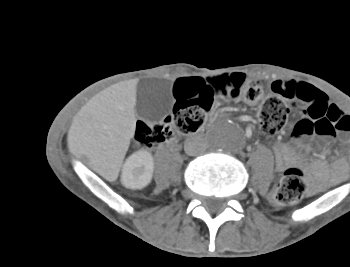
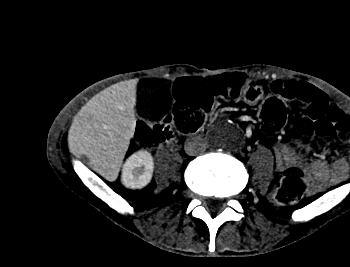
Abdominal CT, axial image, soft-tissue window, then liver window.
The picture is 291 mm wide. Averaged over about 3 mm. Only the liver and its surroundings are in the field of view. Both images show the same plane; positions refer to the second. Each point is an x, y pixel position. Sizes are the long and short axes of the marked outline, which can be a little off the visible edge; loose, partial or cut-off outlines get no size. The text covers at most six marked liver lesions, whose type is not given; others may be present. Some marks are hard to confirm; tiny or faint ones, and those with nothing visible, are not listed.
FINDINGS: There is a hypoattenuating lesion in the right hepatic lobe, measuring about 5 mm. At this size it is too small to characterize. It lies at (84, 159).
IMPRESSION: Hypoattenuating lesion, 5 mm, in the right hepatic lobe.